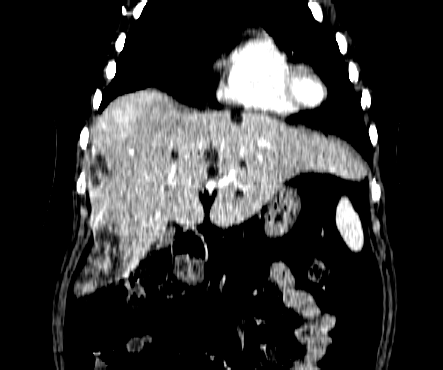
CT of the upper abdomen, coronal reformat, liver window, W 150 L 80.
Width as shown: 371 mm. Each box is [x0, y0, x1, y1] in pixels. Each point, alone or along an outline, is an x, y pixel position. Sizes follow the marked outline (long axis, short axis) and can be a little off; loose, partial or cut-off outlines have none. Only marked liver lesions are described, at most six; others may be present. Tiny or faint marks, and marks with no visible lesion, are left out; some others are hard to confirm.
- Findings: Six marked liver lesions are seen on this plane. (1) Large hypoattenuating mass in the right liver lobe, at (109, 255). (2) Hypoattenuating lesion, in the right hepatic lobe, at (96, 167). This plane passes near its edge. (3) Lobulated hypoattenuating focal lesion, 2.6 x 1.3 cm overall, in the left liver lobe, within [204, 149, 218, 178]. (4) Ovoid hypoattenuating lesion, 1.6 x 1.0 cm, in the left liver lobe, within [231, 107, 241, 124]. (5) 1.0 x 0.5 cm hypoattenuating lesion in the liver, within [172, 149, 177, 160]. (6) Hypoattenuating lesion, 0.8 x 0.6 cm, in the left hepatic lobe, within [236, 191, 244, 196].
- Appearance: Lesion 1's attenuation is about 60 HU; the adjacent liver is about 110 HU. Its attenuation is heterogeneous, from about 25 to 100 HU.
- Impression: Six liver lesions in both lobes on this plane. All are hypoattenuating to the liver.